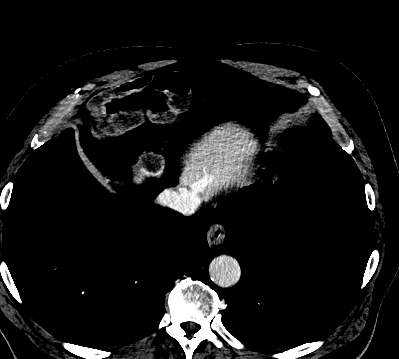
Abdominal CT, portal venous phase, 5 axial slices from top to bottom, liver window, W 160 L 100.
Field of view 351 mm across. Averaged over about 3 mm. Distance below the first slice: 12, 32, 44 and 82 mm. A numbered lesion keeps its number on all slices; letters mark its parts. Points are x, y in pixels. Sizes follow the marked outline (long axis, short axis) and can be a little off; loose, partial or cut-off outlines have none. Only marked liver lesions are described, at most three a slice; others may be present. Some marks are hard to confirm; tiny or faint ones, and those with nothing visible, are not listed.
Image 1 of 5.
(1) A poorly enhancing, hypoattenuating focal lesion is seen in the liver. It is larger on the slices below. It is hypoattenuating to the liver parenchyma by about 90 HU (35 versus 125 HU). It lies at (151, 163).
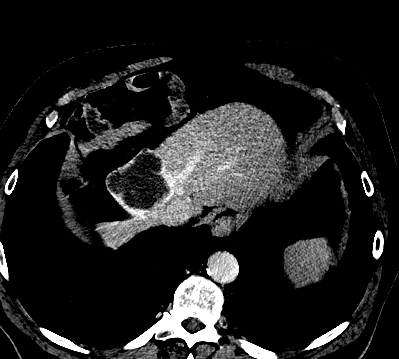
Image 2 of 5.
(1) There is a poorly enhancing, hypoattenuating mass lesion in the liver, subcapsular, measuring about 5.5 x 5.0 cm. Its attenuation is about 35 HU; the adjacent liver is about 120 HU.
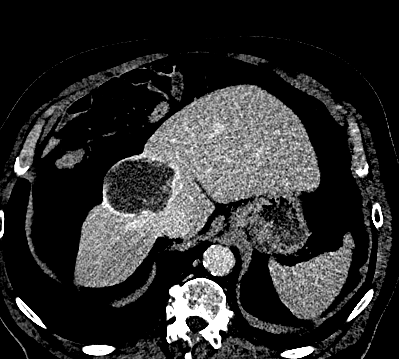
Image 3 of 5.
(1) This slice shows a hypoattenuating, poorly enhancing mass in the liver, subcapsular, about 6.4 x 5.0 cm. It measures about 45 HU against about 125 HU in the liver around it. It is well circumscribed.
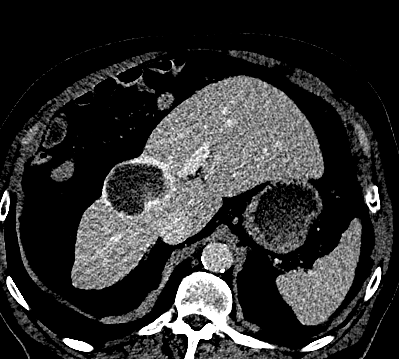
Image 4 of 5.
(1) Hypoattenuating, poorly enhancing lesion in the liver, about 5.4 x 4.5 cm. It is hypoattenuating to the liver parenchyma by about 75 HU (45 versus 120 HU). It is well defined.
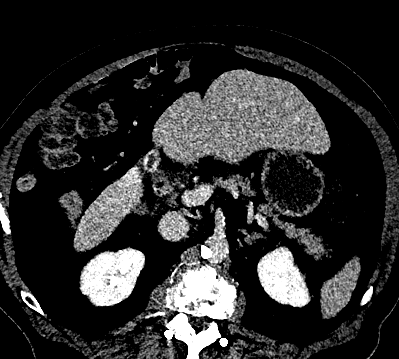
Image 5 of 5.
No marked lesion here. Liver attenuation is about 105 HU.
IMPRESSION: The scan holds one marked liver lesion in both lobes. It spans 62 mm transverse, 55 mm anteroposterior and 61 mm craniocaudal, volume about 96 mL.